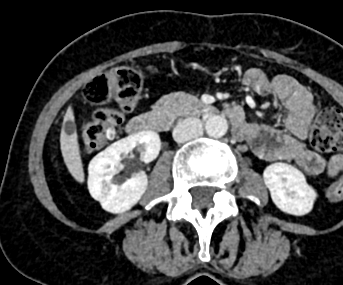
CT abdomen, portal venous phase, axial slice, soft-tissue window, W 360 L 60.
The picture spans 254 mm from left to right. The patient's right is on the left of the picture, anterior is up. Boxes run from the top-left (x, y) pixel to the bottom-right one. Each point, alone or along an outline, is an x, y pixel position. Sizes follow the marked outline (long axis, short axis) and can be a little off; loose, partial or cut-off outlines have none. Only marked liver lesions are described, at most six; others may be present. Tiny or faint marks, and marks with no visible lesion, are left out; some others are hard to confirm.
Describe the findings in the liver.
There is a focal lesion in the right hepatic lobe, subcapsular, measuring about 9 by 7 mm.
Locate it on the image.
Its outline runs through 68,123 71,123 73,125 73,131 70,134 66,133 65,131 65,127.